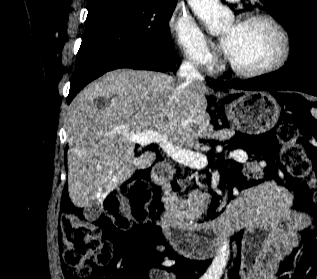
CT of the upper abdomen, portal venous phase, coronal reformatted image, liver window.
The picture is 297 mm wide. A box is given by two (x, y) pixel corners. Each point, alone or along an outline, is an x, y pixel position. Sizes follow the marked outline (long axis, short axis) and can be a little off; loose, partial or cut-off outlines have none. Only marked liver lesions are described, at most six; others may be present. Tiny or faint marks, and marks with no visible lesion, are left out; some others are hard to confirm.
Five marked liver lesions are seen on this plane. (1) Hypoattenuating, poorly enhancing lesion, 25 x 18 mm, in the right hepatic lobe, outline (93, 197) (99, 197) (100, 199) (101, 206) (99, 211) (101, 212) (101, 214) (99, 214) (97, 219) (95, 219) (94, 221) (89, 221) (85, 217) (84, 206) (85, 204) (88, 203) (89, 199) (91, 199). (2) 16 x 13 mm hypoattenuating, poorly enhancing lesion in the right hepatic lobe, outline (99, 96) (104, 96) (109, 98) (109, 105) (107, 107) (98, 108) (96, 106) (94, 99). (3) Hypoattenuating focal lesion, in the liver, at (176, 82). (4) Hypoattenuating lesion, in the liver, at (166, 119). (5) Hypoattenuating lesion, in the liver, at (196, 128). Lesion 1's attenuation is about 50 HU; the adjacent liver is about 85 HU.